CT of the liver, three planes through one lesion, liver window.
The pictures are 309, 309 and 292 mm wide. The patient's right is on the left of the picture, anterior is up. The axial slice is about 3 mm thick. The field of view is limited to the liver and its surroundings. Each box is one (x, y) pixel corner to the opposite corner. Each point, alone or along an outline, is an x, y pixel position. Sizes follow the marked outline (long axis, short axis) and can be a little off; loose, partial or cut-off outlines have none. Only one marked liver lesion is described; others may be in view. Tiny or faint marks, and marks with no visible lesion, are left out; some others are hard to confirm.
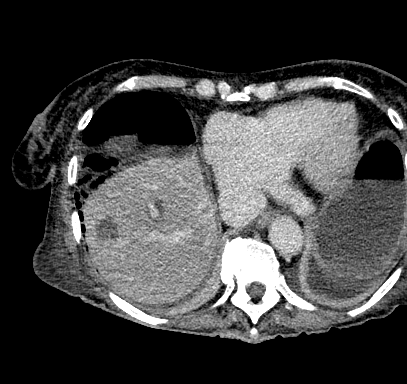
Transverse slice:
There is a round hypoattenuating lesion in the right liver lobe, measuring about 1.9 x 1.9 cm. Its attenuation is about 30 HU; the adjacent liver is about 70 HU. It lies within (95, 216) to (117, 240).
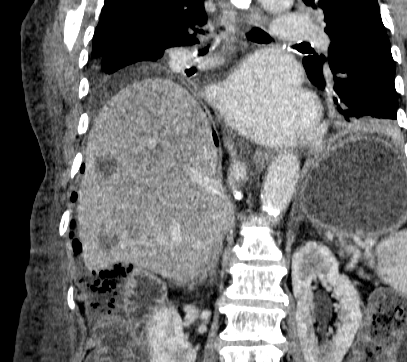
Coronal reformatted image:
1.9 x 1.8 cm. Location on the image: (95, 154) to (117, 178).
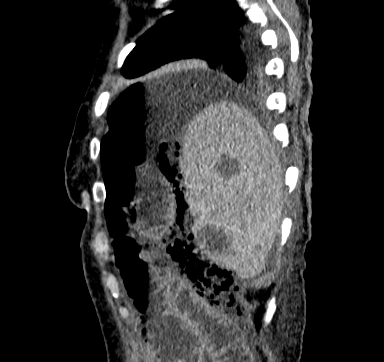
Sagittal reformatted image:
1.9 x 1.8 cm. Location on the image: (216, 154) to (239, 178).
Summary: The lesion is 1.8 x 1.9 x 1.9 cm in extent (transverse x anteroposterior x craniocaudal), about 3 mL.